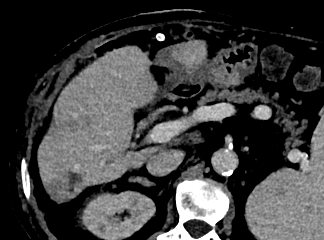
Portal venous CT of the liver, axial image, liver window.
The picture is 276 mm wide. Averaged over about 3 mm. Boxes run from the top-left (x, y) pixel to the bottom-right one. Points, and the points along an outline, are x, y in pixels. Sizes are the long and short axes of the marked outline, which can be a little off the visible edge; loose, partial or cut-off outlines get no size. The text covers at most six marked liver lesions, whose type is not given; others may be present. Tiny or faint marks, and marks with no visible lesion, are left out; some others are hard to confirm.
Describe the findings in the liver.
This slice shows two marked areas that join into one lesion outside it. (1a) 14 x 13 mm poorly enhancing, hypoattenuating part in the liver, outline 69,172 77,173 81,177 81,180 73,187 69,187 67,185 67,175. (1b) Faintly hypoattenuating part in the liver, at (54, 188).
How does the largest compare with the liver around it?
Part 1a's attenuation is about 45 HU; the adjacent liver is about 90 HU.